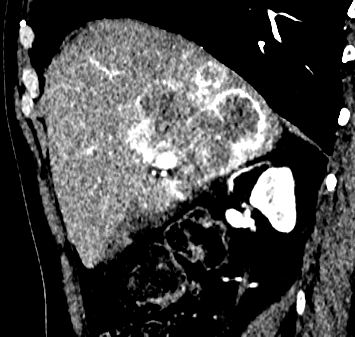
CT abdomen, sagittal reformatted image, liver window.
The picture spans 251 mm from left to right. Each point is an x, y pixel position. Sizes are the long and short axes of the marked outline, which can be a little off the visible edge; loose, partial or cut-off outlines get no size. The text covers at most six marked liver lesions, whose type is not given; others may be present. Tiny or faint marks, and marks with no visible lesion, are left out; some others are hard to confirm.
{"findings": "Two focal liver lesions are marked on this plane. (1) Large hypoattenuating lesion in the liver, at (205, 142). (2) Hypoattenuating lesion in the liver, at (207, 72).", "appearance": "Lesion 1 is hypoattenuating to the liver parenchyma by about 40 HU (60 versus 100 HU). It is heterogeneous, ranging from about 30 to 105 HU. Its outline is notched, as when neighboring lesions touch.", "impression": "Two liver lesions on this plane."}